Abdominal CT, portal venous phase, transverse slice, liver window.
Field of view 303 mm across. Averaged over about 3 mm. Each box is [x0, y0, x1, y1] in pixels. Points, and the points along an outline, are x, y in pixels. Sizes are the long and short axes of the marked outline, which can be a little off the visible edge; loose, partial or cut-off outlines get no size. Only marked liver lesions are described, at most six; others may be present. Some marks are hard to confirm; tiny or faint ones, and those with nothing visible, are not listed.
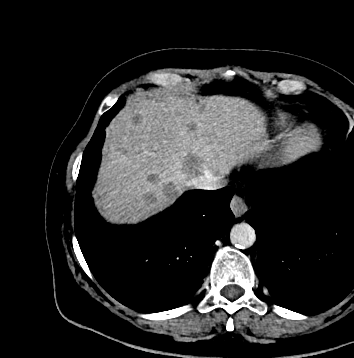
FINDINGS: Six marked liver lesions are seen on this slice. (1) Rounded hypoattenuating focal lesion, 1.9 x 1.9 cm, in the liver, within [182, 154, 202, 175]. (2) Round hypoattenuating lesion, 1.3 x 1.2 cm, in the liver, within [163, 182, 176, 196]. (3) Hypoattenuating lesion, 1.0 x 0.8 cm, in the right liver lobe, within [145, 193, 155, 202]. (4) Hypoattenuating focal lesion, 0.9 cm, in the liver, within [132, 114, 141, 123]. (5) Hypoattenuating focal lesion, 0.9 cm, in the liver, within [148, 174, 157, 182]. (6) 0.8 cm hypoattenuating lesion in the left liver lobe, within [188, 123, 196, 130]. Lesion 6 is too small to characterize. Lesion 1's attenuation is about 60 HU; the adjacent liver is about 95 HU.
Impression: Six liver lesions in both lobes, the largest 1.9 cm on this slice. All are hypoattenuating to the liver.